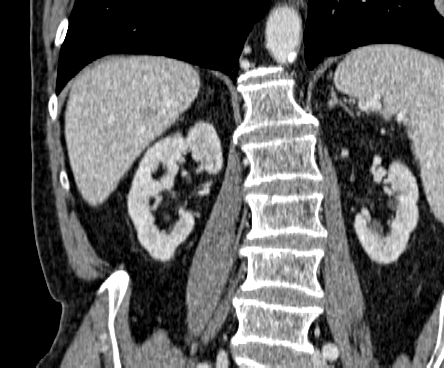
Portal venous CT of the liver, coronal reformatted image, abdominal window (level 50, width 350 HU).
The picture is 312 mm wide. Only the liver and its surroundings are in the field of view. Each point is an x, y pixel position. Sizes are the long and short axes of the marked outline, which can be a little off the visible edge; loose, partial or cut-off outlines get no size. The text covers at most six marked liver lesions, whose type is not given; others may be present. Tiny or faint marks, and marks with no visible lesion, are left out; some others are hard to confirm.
- Findings: There is a hypoattenuating lesion in the right lobe, measuring about 0.9 cm. It is too small to characterize.
- Position: (148, 111).
- Impression: Hypoattenuating lesion, 9 mm, in the right lobe.